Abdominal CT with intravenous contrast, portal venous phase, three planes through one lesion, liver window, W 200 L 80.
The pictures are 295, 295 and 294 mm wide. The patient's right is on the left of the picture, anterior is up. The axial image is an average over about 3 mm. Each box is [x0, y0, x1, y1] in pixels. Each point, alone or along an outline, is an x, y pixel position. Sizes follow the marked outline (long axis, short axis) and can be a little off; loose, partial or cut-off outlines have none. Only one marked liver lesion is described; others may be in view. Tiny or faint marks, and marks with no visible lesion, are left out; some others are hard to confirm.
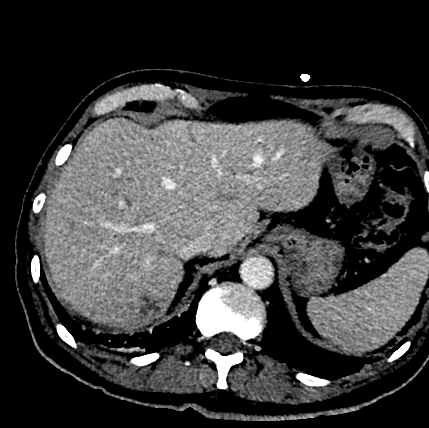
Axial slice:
This slice shows a round poorly enhancing, hypoattenuating focal lesion in the right lobe, posteriorly, about 17 by 15 mm. It is hypoattenuating to the liver parenchyma by about 35 HU (45 versus 80 HU). Position: [140, 294, 163, 315].
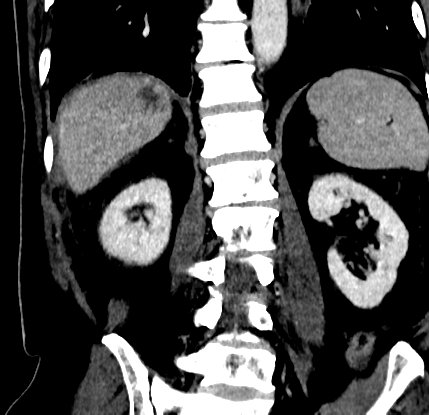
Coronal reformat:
20 by 17 mm. Its bounding box is [137, 86, 163, 110].
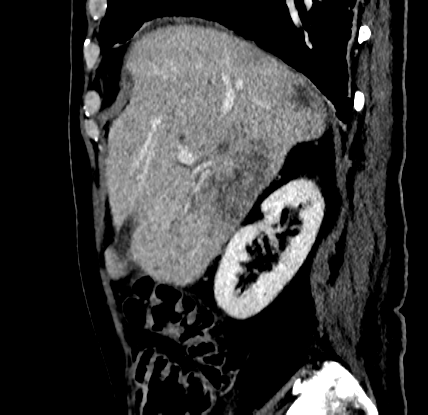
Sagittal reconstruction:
19 by 16 mm. Position: [292, 84, 316, 110].
IMPRESSION: The lesion has a longest axial diameter of 19 mm over all slices, spans 18 mm from top to bottom and holds about 3 mL.